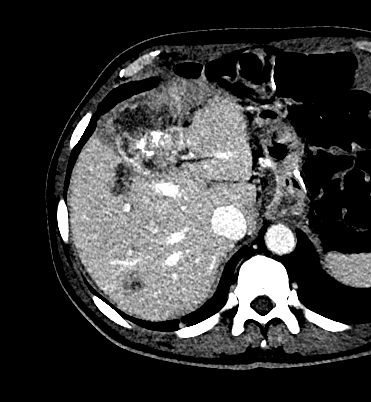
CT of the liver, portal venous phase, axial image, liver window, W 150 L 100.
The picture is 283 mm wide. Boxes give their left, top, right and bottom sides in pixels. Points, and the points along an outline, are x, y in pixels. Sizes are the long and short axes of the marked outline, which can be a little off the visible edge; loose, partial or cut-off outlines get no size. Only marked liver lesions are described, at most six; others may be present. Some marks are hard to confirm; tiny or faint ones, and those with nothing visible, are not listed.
- Findings: This slice shows two marked liver lesions. (1) Large heterogeneous lesion mostly in the right hepatic lobe, at (139, 132). (2) 1.4 x 1.1 cm hypoattenuating focal lesion in the right lobe, toward the back, within left=125, top=277, right=142, bottom=290.
- Appearance: Lesion 1 is heterogeneous, ranging from about 40 to 165 HU. It may consist of adjoining lesions. It contains markedly hyperattenuating material (over 300 HU) at (141, 145).
- Impression: Multiple liver lesions in the right lobe.